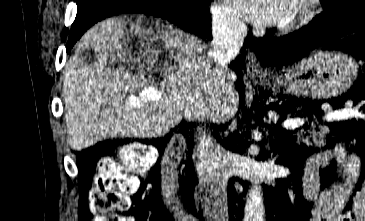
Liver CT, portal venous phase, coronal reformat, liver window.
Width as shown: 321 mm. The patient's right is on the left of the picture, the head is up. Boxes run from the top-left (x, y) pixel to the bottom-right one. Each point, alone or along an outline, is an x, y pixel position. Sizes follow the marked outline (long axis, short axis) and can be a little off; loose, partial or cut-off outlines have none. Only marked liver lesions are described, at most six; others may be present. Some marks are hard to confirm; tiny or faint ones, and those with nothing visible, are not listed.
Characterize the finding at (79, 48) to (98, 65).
Hypoattenuating, poorly enhancing lesion in the right lobe, about 18 x 17 mm. Its attenuation is about 45 HU; the adjacent liver is about 95 HU.
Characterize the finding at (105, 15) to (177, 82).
Lobulated poorly enhancing, hypoattenuating lesion in the right liver lobe, abutting the liver capsule, about 65 x 61 mm overall. It is hypoattenuating to the liver parenchyma by about 35 HU (55 versus 90 HU). It may consist of adjoining lesions.